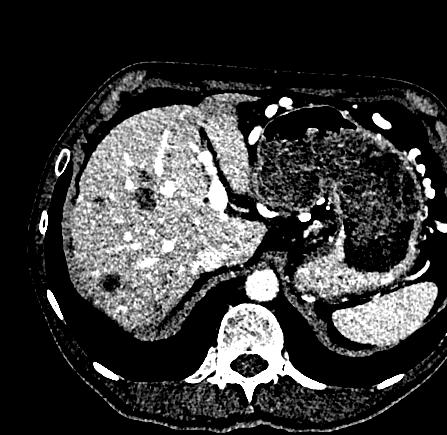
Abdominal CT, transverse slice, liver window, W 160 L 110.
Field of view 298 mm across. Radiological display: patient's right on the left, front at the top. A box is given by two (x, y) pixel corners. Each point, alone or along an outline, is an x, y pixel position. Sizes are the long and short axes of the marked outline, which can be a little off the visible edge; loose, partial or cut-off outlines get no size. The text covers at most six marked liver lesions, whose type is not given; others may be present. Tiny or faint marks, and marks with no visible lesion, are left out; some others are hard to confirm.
Four focal liver lesions are marked on this slice. (1) 1.5 x 1.2 cm hypoattenuating lesion in the liver, outline (141, 189) (148, 189) (152, 193) (155, 202) (152, 207) (146, 209) (140, 207) (136, 195). (2) Hypoattenuating focal lesion, 1.3 x 1.2 cm, in the right hepatic lobe, posteriorly, outline (108, 274) (115, 274) (119, 277) (118, 287) (111, 291) (103, 288) (101, 284) (103, 277). (3) 0.6 cm hypoattenuating lesion in the right lobe, within (96, 197)-(104, 204). (4) Hypoattenuating focal lesion in the liver, at (144, 176). Lesion 1's attenuation is about 50 HU; the adjacent liver is about 135 HU. Its margin is well defined.